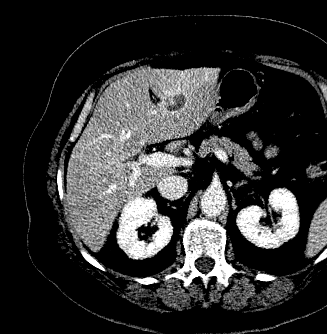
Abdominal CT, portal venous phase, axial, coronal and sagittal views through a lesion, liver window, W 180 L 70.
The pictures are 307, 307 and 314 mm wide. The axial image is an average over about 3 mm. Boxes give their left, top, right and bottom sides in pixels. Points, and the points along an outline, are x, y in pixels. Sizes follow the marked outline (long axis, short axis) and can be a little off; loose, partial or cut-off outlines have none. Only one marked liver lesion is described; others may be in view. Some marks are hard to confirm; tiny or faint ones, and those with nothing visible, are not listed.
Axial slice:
Poorly enhancing, hypoattenuating focal lesion in the left liver lobe, about 1.9 x 1.4 cm. Its attenuation is about 50 HU; the adjacent liver is about 90 HU. It lies within left=166, top=94, right=184, bottom=110.
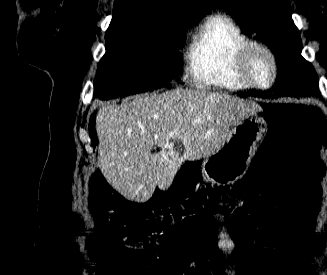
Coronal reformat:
2.0 x 1.7 cm. Position: left=167, top=138, right=184, bottom=157.
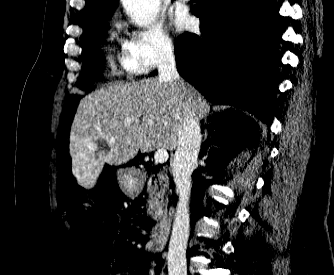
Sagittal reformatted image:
Position: (102, 148).
IMPRESSION: Poorly enhancing, hypoattenuating focal lesion in the left liver lobe.